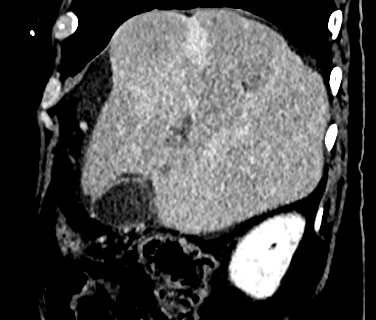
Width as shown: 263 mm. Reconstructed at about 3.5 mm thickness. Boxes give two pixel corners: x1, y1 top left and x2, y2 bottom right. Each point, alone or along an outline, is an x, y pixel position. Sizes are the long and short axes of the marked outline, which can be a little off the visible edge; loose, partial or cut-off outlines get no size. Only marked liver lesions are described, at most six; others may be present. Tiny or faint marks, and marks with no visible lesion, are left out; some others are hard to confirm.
Portal venous CT of the liver, sagittal reconstruction, liver window, W 160 L 80.
- Findings: One marked liver lesion appears as two separate parts on this plane. (1a) Large faintly hypoattenuating part, in the right liver lobe, at (240, 56). (1b) Large slightly hypoattenuating part in the right hepatic lobe, subcapsular, at (149, 50).
- Appearance: Part 1a's attenuation is about 95 HU; the adjacent liver is about 105 HU. Its outline is notched, as when neighboring lesions touch.